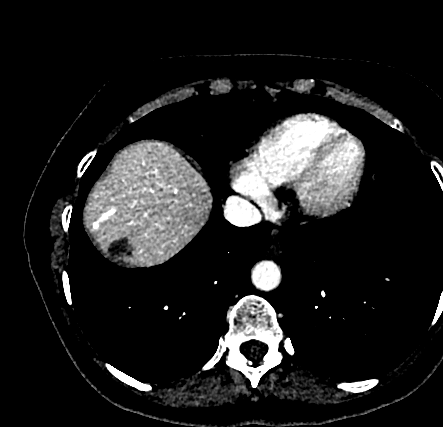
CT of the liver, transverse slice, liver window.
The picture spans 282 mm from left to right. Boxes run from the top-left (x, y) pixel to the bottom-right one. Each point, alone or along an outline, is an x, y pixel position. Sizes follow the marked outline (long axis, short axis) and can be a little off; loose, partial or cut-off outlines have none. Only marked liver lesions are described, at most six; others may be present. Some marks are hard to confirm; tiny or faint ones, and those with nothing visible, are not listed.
FINDINGS: Hypoattenuating lesion in the right lobe, about 16 by 13 mm. It is hypoattenuating to the liver parenchyma by about 75 HU (50 versus 125 HU). It is well defined. It lies within (108, 238) to (132, 258).
IMPRESSION: Hypoattenuating lesion in the right lobe, up to 1.6 cm here.